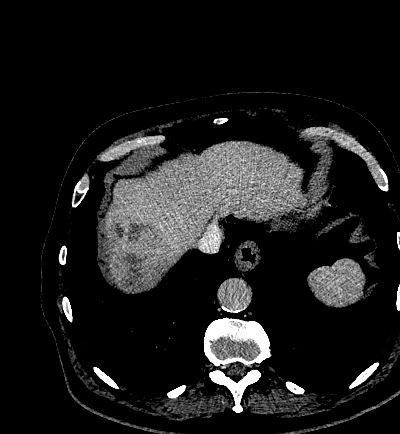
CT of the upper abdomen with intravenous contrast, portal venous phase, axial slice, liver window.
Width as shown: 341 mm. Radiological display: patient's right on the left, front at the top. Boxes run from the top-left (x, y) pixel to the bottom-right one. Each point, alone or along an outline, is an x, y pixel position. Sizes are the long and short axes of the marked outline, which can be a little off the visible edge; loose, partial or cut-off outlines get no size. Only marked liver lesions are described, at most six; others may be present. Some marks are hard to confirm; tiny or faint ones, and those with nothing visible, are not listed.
{"findings": "There is a lesion with heterogeneous contrast enhancement in the right lobe. This slice passes near its upper end.", "position": "It lies at (136, 244).", "impression": "Lesion with heterogeneous contrast enhancement in the right lobe."}